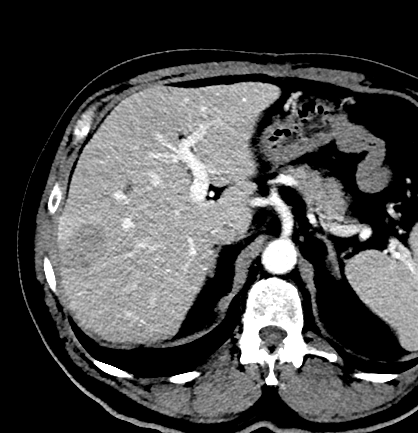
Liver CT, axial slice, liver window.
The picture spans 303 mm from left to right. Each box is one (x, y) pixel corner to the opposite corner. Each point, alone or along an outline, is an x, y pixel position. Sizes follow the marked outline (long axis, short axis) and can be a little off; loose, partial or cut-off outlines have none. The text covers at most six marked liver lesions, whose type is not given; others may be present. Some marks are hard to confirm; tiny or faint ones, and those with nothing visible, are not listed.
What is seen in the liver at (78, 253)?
Ovoid faintly hypoattenuating mass lesion in the right liver lobe, about 37 x 24 mm. It measures about 75 HU against about 85 HU in the liver around it.
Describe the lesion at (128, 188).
Hypoattenuating lesion in the right lobe, about 8 x 6 mm. At this size it is too small to characterize.